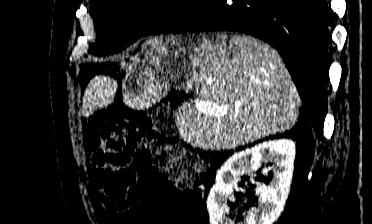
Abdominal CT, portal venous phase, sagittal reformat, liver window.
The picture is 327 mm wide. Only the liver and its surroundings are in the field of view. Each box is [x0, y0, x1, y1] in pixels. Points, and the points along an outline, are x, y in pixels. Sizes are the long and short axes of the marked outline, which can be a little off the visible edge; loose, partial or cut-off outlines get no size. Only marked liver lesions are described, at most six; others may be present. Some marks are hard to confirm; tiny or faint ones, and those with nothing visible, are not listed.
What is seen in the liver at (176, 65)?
Large lobulated hypoattenuating, poorly enhancing mass mostly in the right hepatic lobe, subcapsular. It is hypoattenuating to the liver parenchyma by about 35 HU (50 versus 85 HU). It may consist of adjoining lesions.
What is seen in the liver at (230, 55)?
Hypoattenuating lesion in the right lobe.